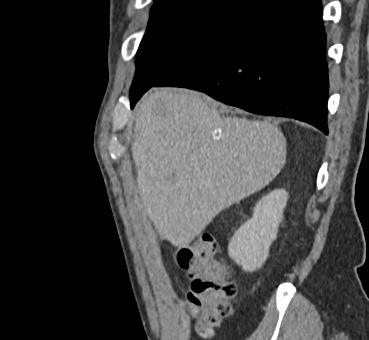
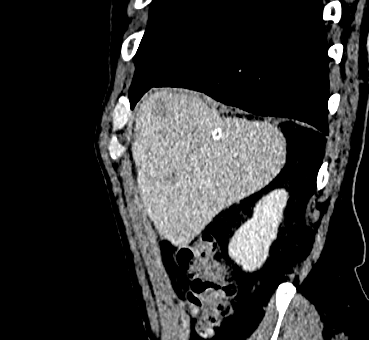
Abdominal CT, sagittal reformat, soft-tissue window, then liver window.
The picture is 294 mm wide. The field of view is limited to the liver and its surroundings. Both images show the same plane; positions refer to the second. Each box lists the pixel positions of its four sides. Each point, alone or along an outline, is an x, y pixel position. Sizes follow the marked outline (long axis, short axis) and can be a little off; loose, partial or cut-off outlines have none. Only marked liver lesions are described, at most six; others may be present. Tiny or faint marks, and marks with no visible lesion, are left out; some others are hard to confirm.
This plane shows three marked liver lesions. (1) 11 x 10 mm round hypoattenuating focal lesion in the right hepatic lobe, within left=167, top=171, right=179, bottom=183. (2) Mildly hypoattenuating lesion in the right lobe, at (160, 111). (3) Nearly isoattenuating focal lesion, in the right hepatic lobe, at (217, 134). This plane passes near its edge. Lesion 1 measures about 60 HU against about 80 HU in the liver around it.